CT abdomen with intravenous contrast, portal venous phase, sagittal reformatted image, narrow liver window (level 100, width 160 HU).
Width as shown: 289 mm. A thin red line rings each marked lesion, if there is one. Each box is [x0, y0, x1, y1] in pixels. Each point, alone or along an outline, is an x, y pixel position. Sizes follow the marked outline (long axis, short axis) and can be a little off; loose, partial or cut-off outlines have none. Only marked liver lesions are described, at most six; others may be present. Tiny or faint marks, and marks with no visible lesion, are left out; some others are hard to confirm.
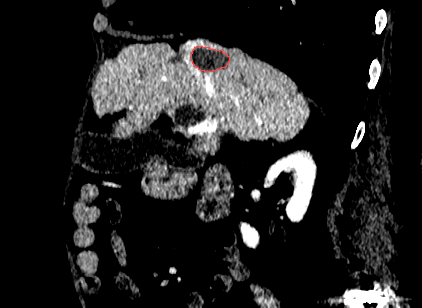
FINDINGS: This plane shows an oval hypoattenuating, poorly enhancing focal lesion mostly in the right hepatic lobe, about 2.6 x 1.5 cm. Its attenuation is about 55 HU; the adjacent liver is about 115 HU.
Conclusion: Oval hypoattenuating, poorly enhancing focal lesion, 2.6 cm, mostly in the right hepatic lobe.